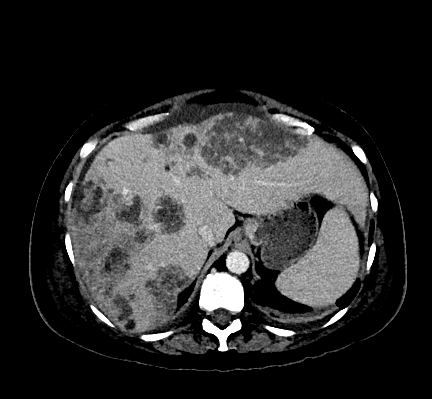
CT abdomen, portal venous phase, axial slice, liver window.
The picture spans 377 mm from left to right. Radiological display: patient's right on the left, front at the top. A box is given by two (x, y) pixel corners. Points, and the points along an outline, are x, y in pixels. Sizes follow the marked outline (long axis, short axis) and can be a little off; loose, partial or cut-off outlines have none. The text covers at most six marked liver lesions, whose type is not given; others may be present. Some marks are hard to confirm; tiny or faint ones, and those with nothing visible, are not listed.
There are seven marked areas on this slice; they are parts of three liver lesions. (1a) Large poorly enhancing, hypoattenuating part in the left lobe, at (235, 139). (1b) Large hypoattenuating part, in the right hepatic lobe, at (103, 267). (2) 4.4 x 3.1 cm hypoattenuating, poorly enhancing lesion mainly in the right lobe, subcapsular, outline (169, 265) (179, 266) (190, 279) (190, 282) (189, 285) (178, 295) (174, 310) (171, 313) (161, 313) (156, 309) (154, 299) (146, 288) (145, 284) (147, 281) (155, 277) (157, 271) (161, 267) (165, 267). (1c) 3.4 x 2.8 cm poorly enhancing, hypoattenuating part in the liver, outline (163, 196) (168, 196) (179, 203) (183, 208) (185, 215) (184, 224) (178, 231) (171, 233) (162, 232) (158, 224) (154, 221) (152, 217) (151, 212) (156, 207) (156, 203) (158, 199). (1d) Hypoattenuating part, 3.4 x 2.0 cm overall, in the right hepatic lobe, toward the back, outline (114, 295) (120, 295) (125, 297) (129, 295) (133, 295) (134, 297) (130, 303) (131, 314) (129, 317) (134, 321) (134, 327) (132, 329) (127, 329) (125, 327) (125, 322) (117, 318) (116, 311) (112, 302). (1e) 1.3 x 0.8 cm poorly enhancing, hypoattenuating part in the left hepatic lobe, outline (195, 167) (202, 170) (203, 172) (202, 175) (188, 174). Part 1a's attenuation is about 45 HU; the adjacent liver is about 90 HU. Its outline is notched, as when neighboring lesions touch.